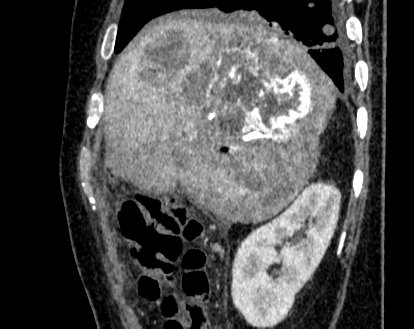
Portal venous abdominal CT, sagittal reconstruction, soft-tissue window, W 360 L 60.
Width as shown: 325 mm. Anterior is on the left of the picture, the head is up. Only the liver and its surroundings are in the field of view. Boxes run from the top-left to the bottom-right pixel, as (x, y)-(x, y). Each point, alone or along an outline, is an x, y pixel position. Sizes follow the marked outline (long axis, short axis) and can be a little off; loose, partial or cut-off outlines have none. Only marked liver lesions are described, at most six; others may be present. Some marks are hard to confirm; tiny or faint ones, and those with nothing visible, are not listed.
- Findings: A large heterogeneous mass is seen in the right hepatic lobe, subcapsular.
- Appearance: It is heterogeneous, ranging from about 30 to 215 HU. It may consist of adjoining lesions. It contains markedly hyperattenuating material (over 300 HU) at (304, 98).
- Position: (256, 144).
- Impression: Large heterogeneous mass in the right hepatic lobe.